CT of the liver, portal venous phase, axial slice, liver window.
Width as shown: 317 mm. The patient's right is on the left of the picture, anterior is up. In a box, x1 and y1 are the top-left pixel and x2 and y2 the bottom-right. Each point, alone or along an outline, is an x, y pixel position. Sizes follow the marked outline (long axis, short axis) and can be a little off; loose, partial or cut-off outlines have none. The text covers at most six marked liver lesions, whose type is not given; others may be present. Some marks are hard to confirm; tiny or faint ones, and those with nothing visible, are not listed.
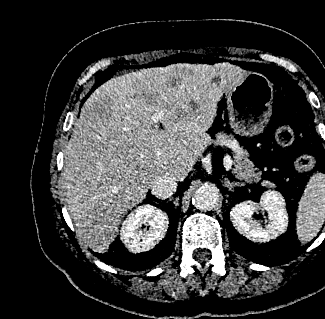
- Findings: There are four marked areas on this slice; they are parts of three liver lesions. (1) Mildly hypoattenuating lesion mostly in the right hepatic lobe, at (98, 111). (2a) Hypoattenuating part in the left lobe, at (179, 71). It is larger on the slices below. (2b) Hypoattenuating part in the left lobe, at (193, 105). This slice passes near its upper end. (3) 10 x 9 mm round hypoattenuating lesion in the left lobe, within x1=212 y1=76 x2=220 y2=85.
- Appearance: Lesion 1's attenuation is about 65 HU; the adjacent liver is about 80 HU.
- Impression: Multiple liver lesions in both lobes. All are hypoattenuating to the liver.